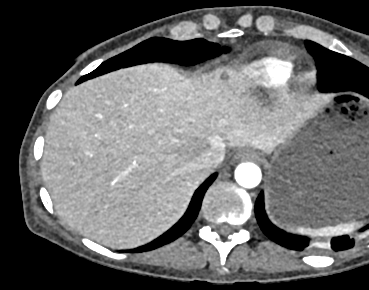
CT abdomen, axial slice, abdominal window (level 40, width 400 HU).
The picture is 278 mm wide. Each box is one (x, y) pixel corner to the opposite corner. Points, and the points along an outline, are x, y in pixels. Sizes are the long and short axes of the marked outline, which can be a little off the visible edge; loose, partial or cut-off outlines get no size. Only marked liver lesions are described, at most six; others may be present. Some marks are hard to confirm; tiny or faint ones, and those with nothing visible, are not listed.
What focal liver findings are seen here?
A hypoattenuating focal lesion is seen in the left liver lobe; it measures about 7 mm on this slice. At this size it is too small to characterize.
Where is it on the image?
Its edge follows 222,73 226,73 228,75 228,78 226,80 220,78 220,75.